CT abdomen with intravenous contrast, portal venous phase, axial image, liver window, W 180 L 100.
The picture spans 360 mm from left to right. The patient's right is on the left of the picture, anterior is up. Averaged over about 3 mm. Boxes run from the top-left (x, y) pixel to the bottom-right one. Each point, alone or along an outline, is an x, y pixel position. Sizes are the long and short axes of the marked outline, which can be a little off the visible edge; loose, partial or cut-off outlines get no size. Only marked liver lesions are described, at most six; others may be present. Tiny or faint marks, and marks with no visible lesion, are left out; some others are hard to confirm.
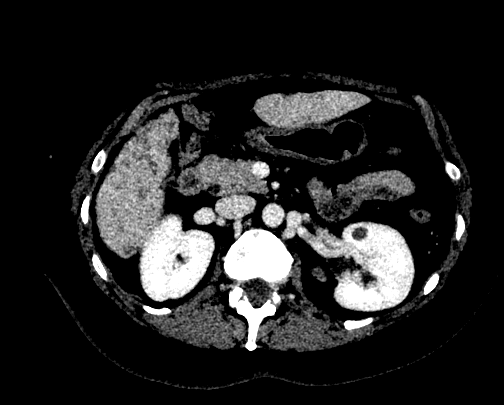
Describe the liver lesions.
Two marked liver lesions are seen on this slice. (1) Hypoattenuating lesion in the right liver lobe, subcapsular, at (126, 251). This slice passes near its lower end. (2) Hypoattenuating focal lesion in the right liver lobe, at (142, 195).